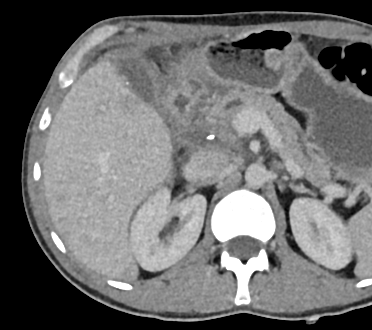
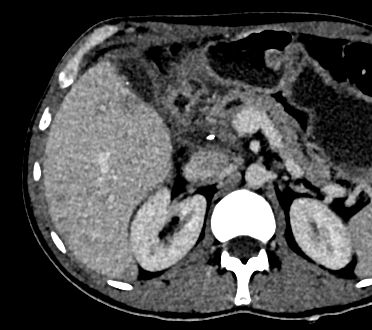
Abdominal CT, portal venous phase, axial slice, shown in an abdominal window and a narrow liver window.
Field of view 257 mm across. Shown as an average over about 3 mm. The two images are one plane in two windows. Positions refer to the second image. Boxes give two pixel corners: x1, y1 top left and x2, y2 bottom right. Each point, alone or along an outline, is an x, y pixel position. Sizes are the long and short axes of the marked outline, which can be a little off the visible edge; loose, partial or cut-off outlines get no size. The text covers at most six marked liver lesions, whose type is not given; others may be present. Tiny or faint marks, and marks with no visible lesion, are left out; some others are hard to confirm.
FINDINGS: A hypoattenuating lesion is seen in the right hepatic lobe, toward the front. It is hypoattenuating to the liver parenchyma by about 20 HU (85 versus 105 HU). It lies at (130, 103).
IMPRESSION: Hypoattenuating lesion in the right hepatic lobe on this slice.